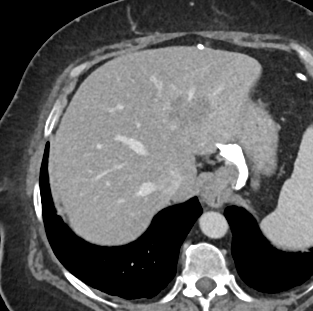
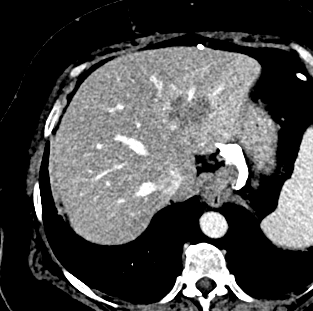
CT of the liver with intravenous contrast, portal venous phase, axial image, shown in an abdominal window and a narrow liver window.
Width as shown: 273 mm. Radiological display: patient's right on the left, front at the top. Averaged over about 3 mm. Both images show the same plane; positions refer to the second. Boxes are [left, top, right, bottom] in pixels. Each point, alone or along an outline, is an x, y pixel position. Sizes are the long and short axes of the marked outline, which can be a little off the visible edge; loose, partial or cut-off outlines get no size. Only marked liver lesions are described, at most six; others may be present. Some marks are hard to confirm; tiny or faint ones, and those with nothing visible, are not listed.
- Findings: Oval hypoattenuating mass lesion in the left lobe, about 3.8 x 2.8 cm.
- Appearance: Its attenuation is about 70 HU; the adjacent liver is about 95 HU.
- Position: [169, 96, 210, 127].
- Impression: Oval hypoattenuating mass lesion in the left lobe, 3.8 cm on this slice.